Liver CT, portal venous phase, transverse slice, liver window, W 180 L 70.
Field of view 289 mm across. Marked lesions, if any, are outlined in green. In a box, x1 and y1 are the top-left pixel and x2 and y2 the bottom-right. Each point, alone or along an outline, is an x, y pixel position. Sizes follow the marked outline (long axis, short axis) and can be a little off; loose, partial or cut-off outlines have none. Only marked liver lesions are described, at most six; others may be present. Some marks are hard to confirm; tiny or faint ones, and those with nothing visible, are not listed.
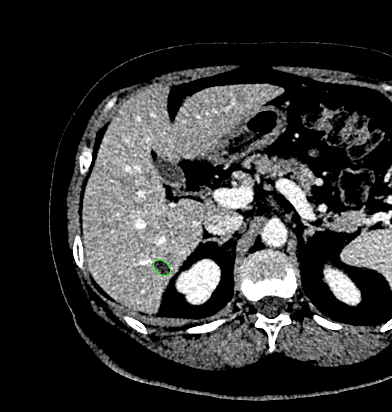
Description: A hypoattenuating lesion is seen in the right liver lobe, posteriorly; it measures about 13 by 9 mm on this slice. It measures about 15 HU against about 90 HU in the liver around it. Its margin is well defined.
Summary: Hypoattenuating lesion in the right liver lobe, up to 1.3 cm here.